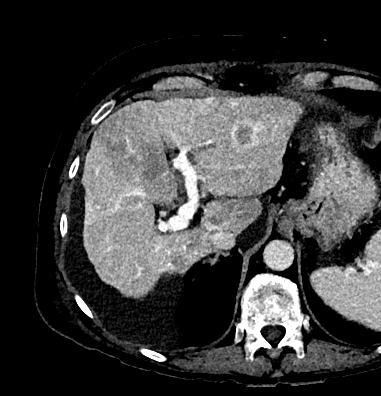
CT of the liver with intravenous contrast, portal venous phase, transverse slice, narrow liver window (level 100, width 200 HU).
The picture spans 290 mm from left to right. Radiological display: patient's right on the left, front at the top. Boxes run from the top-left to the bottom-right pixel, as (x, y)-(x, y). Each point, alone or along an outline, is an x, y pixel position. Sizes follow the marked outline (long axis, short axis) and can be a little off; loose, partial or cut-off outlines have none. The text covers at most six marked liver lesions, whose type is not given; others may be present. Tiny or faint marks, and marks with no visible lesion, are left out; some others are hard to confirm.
Findings: At least three marked liver lesions are seen on this slice. (1) Large lobulated slightly hypoattenuating mass lesion mainly in the right lobe, at (145, 161). (2) 1.5 x 1.3 cm rounded hypoattenuating lesion in the left liver lobe, within (236, 126)-(252, 144). (3) Hypoattenuating lesion, 0.8 x 0.6 cm, in the right liver lobe, toward the back, within (173, 258)-(183, 265). Lesion 3 is too small to characterize. Lesion 1 is hypoattenuating to the liver parenchyma by about 15 HU (105 versus 120 HU). It could be a cluster of lesions or two adjacent lesions that have merged.
IMPRESSION: Multiple liver lesions in both lobes. All are hypoattenuating to the liver.